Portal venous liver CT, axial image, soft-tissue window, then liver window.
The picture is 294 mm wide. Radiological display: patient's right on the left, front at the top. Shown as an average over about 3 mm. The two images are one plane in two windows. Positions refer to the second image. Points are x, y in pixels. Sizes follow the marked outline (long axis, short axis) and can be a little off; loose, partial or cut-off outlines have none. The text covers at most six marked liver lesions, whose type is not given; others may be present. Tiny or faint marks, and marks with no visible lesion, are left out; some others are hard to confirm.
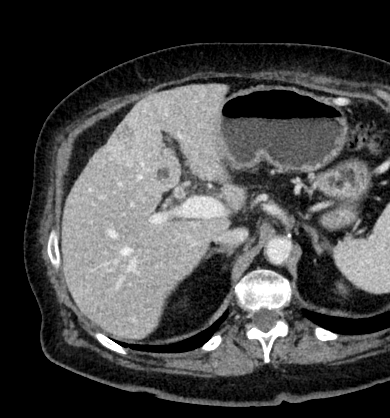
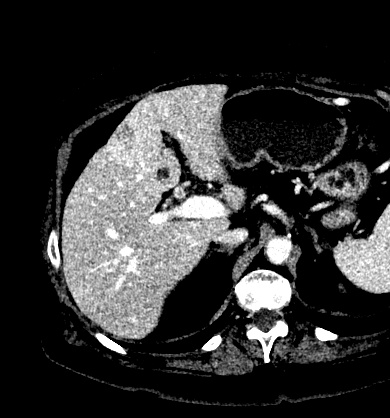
- Findings: This slice shows two marked liver lesions. (1) 11 x 10 mm rounded hypoattenuating focal lesion in the right lobe, at (163, 174). (2) Hypoattenuating focal lesion in the right liver lobe, toward the front, at (126, 128). It is larger on the slices below.
- Appearance: Lesion 1's attenuation is about 30 HU; the adjacent liver is about 115 HU. Its margin is well defined.
- Impression: Two liver lesions in the right lobe on this slice.